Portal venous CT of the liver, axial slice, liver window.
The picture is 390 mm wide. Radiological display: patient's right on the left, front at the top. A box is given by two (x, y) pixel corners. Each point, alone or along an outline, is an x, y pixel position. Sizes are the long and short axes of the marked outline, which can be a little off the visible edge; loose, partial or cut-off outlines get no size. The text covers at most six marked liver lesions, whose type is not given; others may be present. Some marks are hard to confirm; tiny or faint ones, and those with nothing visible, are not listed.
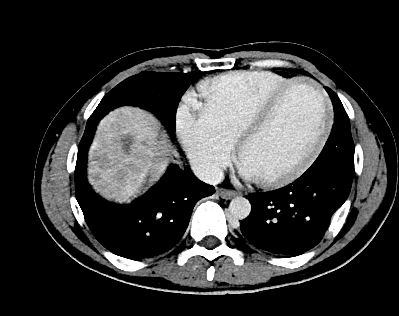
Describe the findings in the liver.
There is an ovoid hypoattenuating mass lesion mainly in the right lobe, measuring about 97 by 61 mm.
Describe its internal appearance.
It measures about 80 HU against about 105 HU in the liver around it.
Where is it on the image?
Location on the image: (88, 106)-(158, 198).